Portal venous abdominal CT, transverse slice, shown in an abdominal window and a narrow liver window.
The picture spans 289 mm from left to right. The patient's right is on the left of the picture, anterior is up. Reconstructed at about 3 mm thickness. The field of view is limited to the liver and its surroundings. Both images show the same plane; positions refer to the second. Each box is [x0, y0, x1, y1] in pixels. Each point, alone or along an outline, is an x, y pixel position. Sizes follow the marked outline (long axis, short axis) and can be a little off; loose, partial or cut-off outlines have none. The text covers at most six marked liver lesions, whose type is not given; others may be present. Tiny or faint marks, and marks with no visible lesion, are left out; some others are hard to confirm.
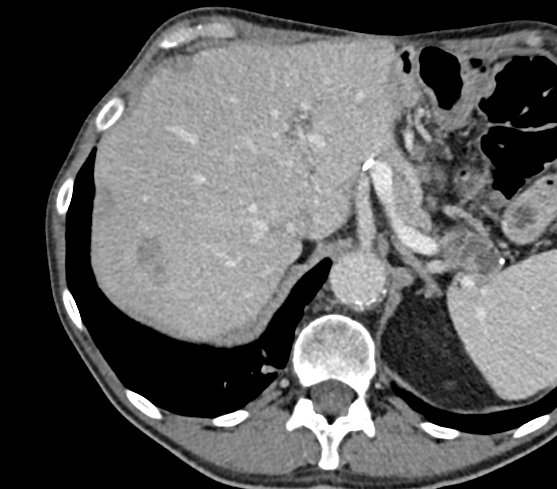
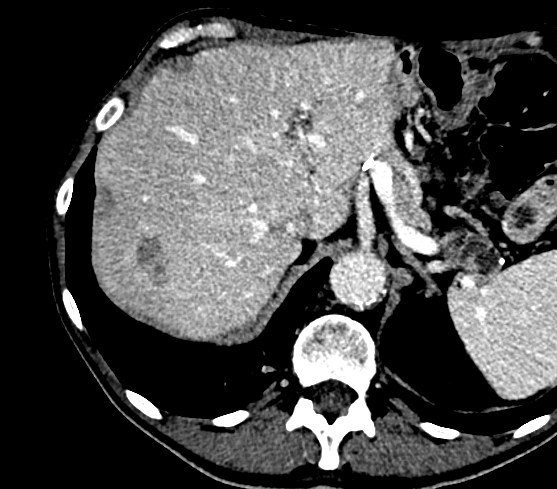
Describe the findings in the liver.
An oval hypoattenuating lesion is seen in the right hepatic lobe; it measures about 26 x 16 mm on this slice.
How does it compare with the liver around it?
It is hypoattenuating to the liver parenchyma by about 25 HU (75 versus 100 HU).
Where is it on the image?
Outline: 145,236 158,238 170,261 171,272 164,282 156,282 150,273 136,261 136,248 139,241.